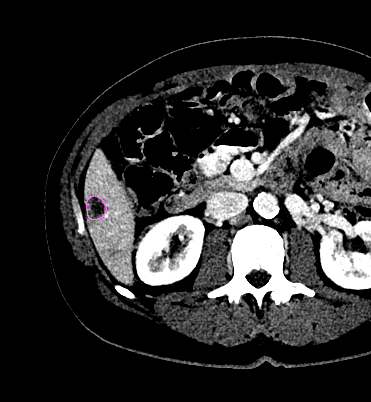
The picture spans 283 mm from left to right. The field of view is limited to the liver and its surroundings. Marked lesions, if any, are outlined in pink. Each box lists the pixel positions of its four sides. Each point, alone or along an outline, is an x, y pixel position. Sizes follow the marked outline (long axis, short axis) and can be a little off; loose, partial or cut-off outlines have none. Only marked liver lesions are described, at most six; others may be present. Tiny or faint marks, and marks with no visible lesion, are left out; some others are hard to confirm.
Liver CT, portal venous phase, axial image, liver window.
- Findings: There is a hypoattenuating, poorly enhancing lesion in the right lobe, measuring about 17 x 14 mm.
- Appearance: It measures about 40 HU against about 120 HU in the liver around it.
- Impression: Hypoattenuating, poorly enhancing lesion in the right lobe, 1.7 cm on this slice.